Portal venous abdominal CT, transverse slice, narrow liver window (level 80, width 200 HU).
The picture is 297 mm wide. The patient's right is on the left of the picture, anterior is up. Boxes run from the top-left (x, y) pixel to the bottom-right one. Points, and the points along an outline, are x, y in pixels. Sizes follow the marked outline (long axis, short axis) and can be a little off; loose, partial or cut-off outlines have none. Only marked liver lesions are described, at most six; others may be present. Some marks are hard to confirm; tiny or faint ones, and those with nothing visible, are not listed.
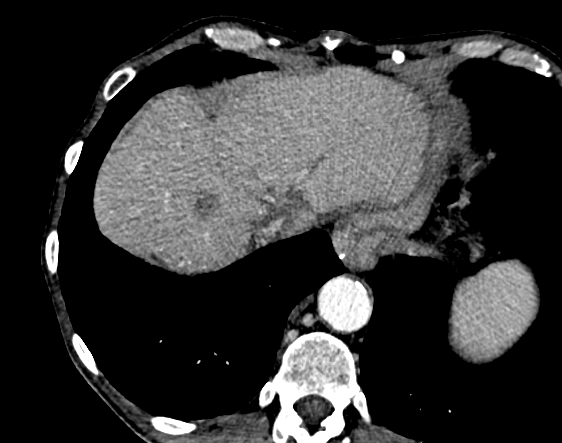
{"findings": "Rounded hypoattenuating focal lesion in the liver, about 17 x 15 mm.", "appearance": "It is hypoattenuating to the liver parenchyma by about 30 HU (60 versus 90 HU).", "position": "198,189 210,190 219,200 220,205 217,212 205,220 200,219 195,214 191,203 192,194.", "impression": "Rounded hypoattenuating focal lesion in the liver, up to 1.7 cm here."}